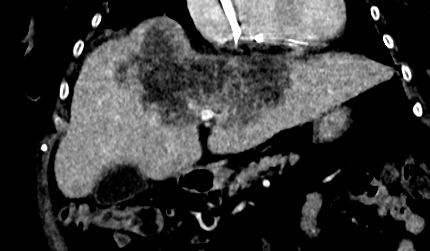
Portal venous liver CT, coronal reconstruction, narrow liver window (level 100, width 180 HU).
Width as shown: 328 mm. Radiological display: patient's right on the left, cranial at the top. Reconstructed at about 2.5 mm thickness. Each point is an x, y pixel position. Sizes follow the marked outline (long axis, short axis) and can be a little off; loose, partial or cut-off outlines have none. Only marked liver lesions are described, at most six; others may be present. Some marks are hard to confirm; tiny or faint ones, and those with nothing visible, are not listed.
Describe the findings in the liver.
Large lobulated hypoattenuating lesion in the liver.
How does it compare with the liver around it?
Its attenuation is about 60 HU; the adjacent liver is about 110 HU. It enhances only in part, measuring from about 30 to 95 HU. It may consist of adjoining lesions.
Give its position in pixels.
Location on the image: (170, 80).